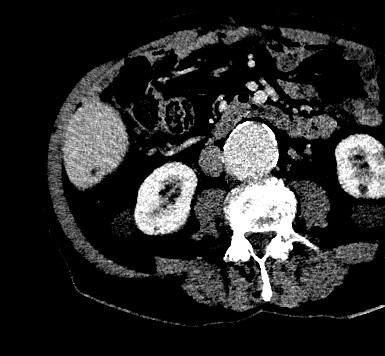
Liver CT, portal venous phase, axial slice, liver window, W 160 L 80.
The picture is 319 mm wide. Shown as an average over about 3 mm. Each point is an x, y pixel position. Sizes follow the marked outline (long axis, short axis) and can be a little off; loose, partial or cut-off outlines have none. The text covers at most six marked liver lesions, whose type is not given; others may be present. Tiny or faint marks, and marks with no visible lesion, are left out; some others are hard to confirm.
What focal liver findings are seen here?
Hypoattenuating focal lesion in the right lobe, about 7 mm. At this size it is too small to characterize.
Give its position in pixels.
Location on the image: (94, 171).